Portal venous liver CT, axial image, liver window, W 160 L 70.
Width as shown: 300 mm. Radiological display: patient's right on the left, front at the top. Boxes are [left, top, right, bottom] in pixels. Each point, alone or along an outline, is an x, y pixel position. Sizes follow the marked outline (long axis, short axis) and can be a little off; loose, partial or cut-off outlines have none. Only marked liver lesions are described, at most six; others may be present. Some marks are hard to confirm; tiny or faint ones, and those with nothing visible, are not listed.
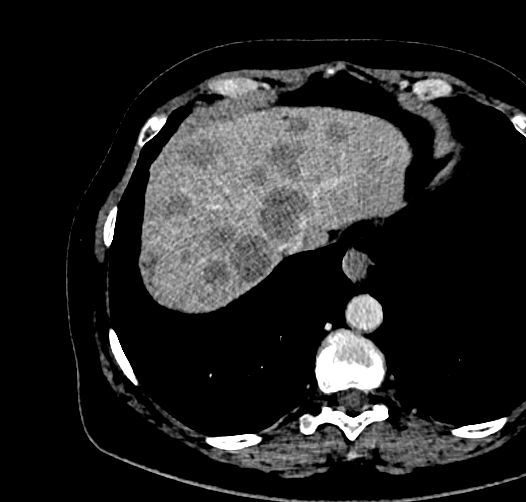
Description: There are five marked areas on this slice; they are parts of three liver lesions. (1a) Hypoattenuating part, 74 x 37 mm overall, in the liver, outline 276,187 293,189 307,200 308,208 301,218 298,231 291,238 272,244 270,264 258,276 246,279 232,274 222,282 208,281 204,275 206,266 225,257 209,244 209,230 229,227 240,234 258,234 258,211 266,194. (1b) Hypoattenuating part mainly in the left lobe, at (283, 158). (2a) Oval faintly hypoattenuating part in the liver, at (201, 153). This slice passes near its upper end. (2b) Slightly hypoattenuating part in the right hepatic lobe, at (177, 204). It is larger on the slices below. (3) Round hypoattenuating lesion, 13 x 12 mm, in the left hepatic lobe, within [326, 122, 347, 142]. Part 1a measures about 60 HU against about 80 HU in the liver around it. Its outline is notched, as when neighboring lesions touch.
Summary: Multiple liver lesions in both lobes. All are hypoattenuating to the liver.